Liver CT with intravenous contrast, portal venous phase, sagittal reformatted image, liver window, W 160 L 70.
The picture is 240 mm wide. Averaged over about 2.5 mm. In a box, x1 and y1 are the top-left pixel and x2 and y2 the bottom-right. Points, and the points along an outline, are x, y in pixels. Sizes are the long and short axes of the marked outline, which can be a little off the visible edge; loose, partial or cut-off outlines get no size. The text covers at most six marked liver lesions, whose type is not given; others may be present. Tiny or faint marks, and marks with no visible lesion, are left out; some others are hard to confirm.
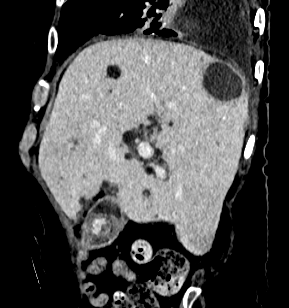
Findings: Four focal liver lesions are marked on this plane. (1) Hypoattenuating mass, 36 by 28 mm, in the right liver lobe, posteriorly, within x1=203 y1=63 x2=241 y2=100. (2) 13 by 11 mm hypoattenuating lesion in the right lobe, within x1=107 y1=65 x2=120 y2=79. (3) 6 mm hypoattenuating lesion in the right lobe, within x1=125 y1=153 x2=131 y2=159. (4) Hypoattenuating lesion, 4 mm, in the right lobe, within x1=169 y1=122 x2=172 y2=125. At this size, lesions 3 and 4 are too small to characterize. Lesion 1 measures about 25 HU against about 100 HU in the liver around it.
Conclusion: Four liver lesions in the right lobe, the largest 3.6 cm on this plane. All are hypoattenuating to the liver.